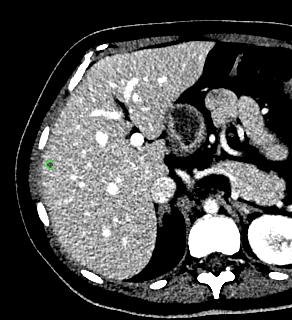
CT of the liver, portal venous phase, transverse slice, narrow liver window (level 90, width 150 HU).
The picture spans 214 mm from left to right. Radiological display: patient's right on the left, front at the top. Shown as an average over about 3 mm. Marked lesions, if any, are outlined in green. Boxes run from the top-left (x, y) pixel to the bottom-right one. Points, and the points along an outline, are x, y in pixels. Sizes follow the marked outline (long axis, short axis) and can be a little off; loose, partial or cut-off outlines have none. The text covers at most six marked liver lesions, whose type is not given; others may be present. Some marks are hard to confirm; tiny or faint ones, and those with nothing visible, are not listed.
Description: A hypoattenuating lesion is seen in the right liver lobe; it measures about 5 mm on this slice. It is too small to characterize.
Summary: Hypoattenuating lesion in the right liver lobe, up to 5 mm here.